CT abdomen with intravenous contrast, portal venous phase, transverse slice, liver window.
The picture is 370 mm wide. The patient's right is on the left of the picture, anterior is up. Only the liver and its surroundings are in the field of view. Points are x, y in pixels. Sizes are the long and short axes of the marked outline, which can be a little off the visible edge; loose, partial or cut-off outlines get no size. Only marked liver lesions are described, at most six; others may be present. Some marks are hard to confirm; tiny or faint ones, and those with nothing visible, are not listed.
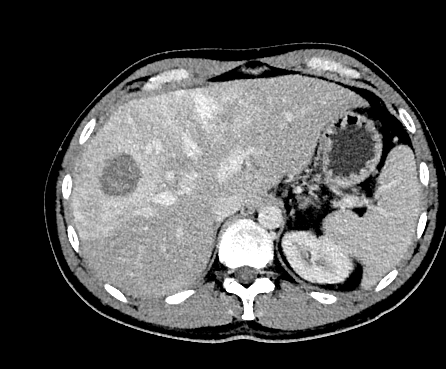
- Findings: At least two marked liver lesions are seen on this slice. (1) Large lesion in the right hepatic lobe, at (114, 173). (2) Faintly hypoattenuating lesion in the left liver lobe, at (224, 119). This slice passes near its lower end.
- Impression: Multiple liver lesions in both lobes.